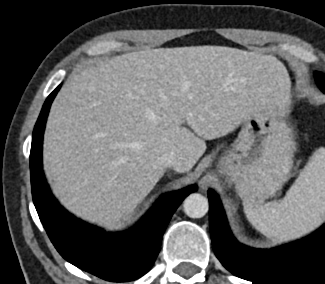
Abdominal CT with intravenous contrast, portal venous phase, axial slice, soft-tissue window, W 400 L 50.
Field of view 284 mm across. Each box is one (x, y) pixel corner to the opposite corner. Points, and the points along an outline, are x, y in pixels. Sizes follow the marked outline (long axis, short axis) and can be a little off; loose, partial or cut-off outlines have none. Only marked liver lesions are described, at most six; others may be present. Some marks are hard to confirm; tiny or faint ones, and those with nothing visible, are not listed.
This slice shows a hypoattenuating lesion in the right lobe, about 0.4 cm. It is too small to characterize. It lies within (52, 179) to (55, 182).